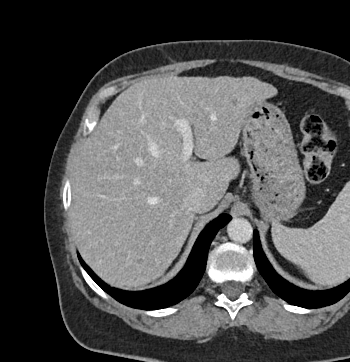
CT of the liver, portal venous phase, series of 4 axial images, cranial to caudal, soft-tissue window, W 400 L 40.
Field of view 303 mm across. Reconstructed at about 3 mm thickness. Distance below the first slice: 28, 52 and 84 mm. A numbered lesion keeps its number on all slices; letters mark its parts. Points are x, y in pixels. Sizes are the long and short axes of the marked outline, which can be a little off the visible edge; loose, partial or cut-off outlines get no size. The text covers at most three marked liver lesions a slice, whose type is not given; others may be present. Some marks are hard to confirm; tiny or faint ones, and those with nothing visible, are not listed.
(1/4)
(1) This slice shows a hypoattenuating lesion in the left liver lobe. This slice passes near its lower end. Position: (234, 101).
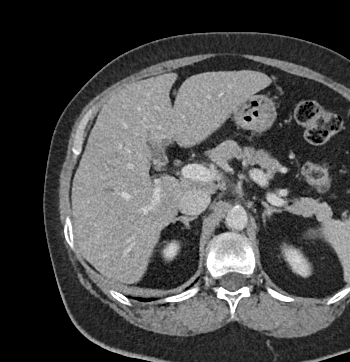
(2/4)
(2) There is a hypoattenuating lesion in the right hepatic lobe, measuring about 0.7 x 0.5 cm. At this size it is too small to characterize. It lies at (108, 189).
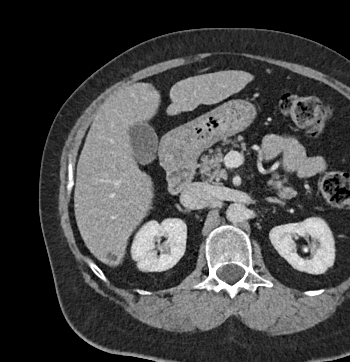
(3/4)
(3) A hypoattenuating lesion is seen in the right liver lobe, posteriorly; it measures about 1.0 x 0.8 cm on this slice. It is hypoattenuating to the liver parenchyma by about 65 HU (15 versus 80 HU). Position: (111, 257).
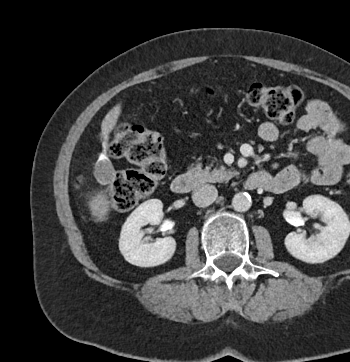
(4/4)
(4) This slice shows an oval focal lesion in the right hepatic lobe, about 1.9 x 1.4 cm.
IMPRESSION: These slices show four marked liver lesions in both lobes.